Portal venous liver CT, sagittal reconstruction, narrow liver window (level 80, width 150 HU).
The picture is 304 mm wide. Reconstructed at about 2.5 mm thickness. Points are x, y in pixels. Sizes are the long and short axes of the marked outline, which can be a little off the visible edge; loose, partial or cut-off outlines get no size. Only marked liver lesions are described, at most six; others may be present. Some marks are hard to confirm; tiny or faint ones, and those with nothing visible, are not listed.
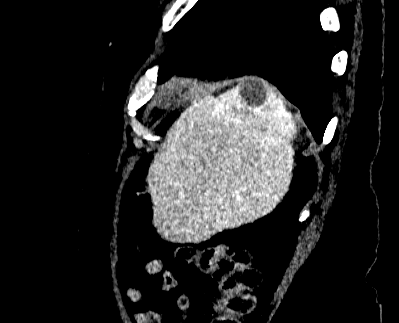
- Findings: This plane shows a round hypoattenuating, poorly enhancing focal lesion in the right liver lobe, posteriorly, subcapsular, about 2.4 x 2.1 cm.
- Appearance: It measures about 55 HU against about 120 HU in the liver around it. It is well circumscribed.
- Impression: Round hypoattenuating, poorly enhancing focal lesion in the right liver lobe, 2.4 cm on this plane.